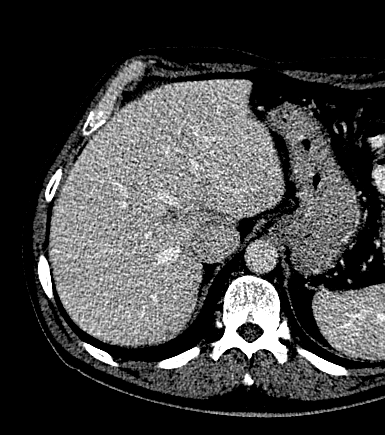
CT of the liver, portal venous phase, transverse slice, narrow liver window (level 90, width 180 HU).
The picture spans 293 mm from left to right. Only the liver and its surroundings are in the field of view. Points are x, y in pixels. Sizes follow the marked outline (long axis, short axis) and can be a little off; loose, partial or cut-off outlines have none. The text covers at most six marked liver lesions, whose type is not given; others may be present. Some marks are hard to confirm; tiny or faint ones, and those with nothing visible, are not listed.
FINDINGS: There is a round hypoattenuating focal lesion in the liver, measuring about 1.1 x 1.0 cm. Its attenuation is about 75 HU; the adjacent liver is about 105 HU. Position: (171, 214).
Summary: Round hypoattenuating focal lesion in the liver, 1.1 cm on this slice.